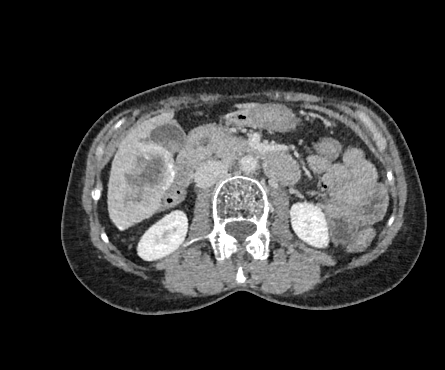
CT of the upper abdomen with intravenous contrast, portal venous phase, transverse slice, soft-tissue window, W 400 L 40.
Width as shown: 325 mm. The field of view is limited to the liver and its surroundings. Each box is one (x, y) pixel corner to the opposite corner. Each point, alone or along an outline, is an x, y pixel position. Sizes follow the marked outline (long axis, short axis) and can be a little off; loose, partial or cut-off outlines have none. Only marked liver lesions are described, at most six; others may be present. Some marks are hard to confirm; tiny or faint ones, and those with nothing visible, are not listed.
- Findings: This slice shows a hypoattenuating mass lesion in the right hepatic lobe.
- Appearance: It measures about 80 HU against about 115 HU in the liver around it. It is partially enhancing, ranging from about 25 to 145 HU.
- Position: (151, 171).
- Impression: Hypoattenuating mass lesion in the right hepatic lobe on this slice.